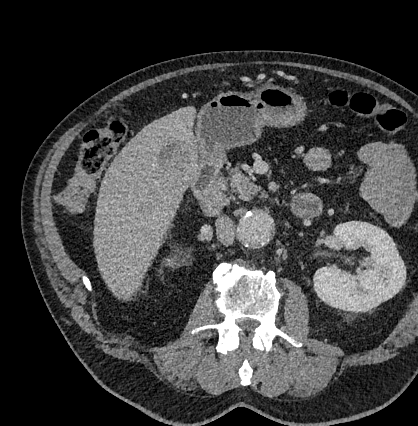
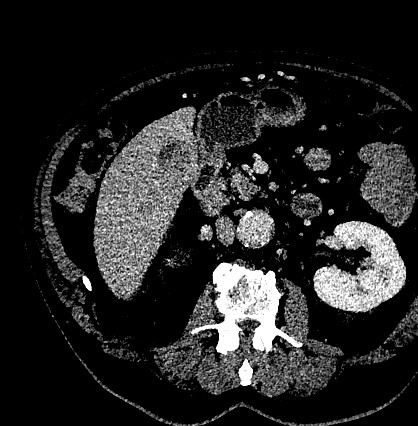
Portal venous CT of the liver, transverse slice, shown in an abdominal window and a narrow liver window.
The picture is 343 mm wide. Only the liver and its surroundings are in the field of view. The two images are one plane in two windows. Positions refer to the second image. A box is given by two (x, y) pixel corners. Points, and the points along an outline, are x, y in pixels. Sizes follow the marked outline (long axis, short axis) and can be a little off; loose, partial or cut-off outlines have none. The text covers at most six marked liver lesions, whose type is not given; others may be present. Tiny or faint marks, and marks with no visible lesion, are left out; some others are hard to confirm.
Findings: There is a rounded hypoattenuating lesion in the liver, measuring about 28 x 26 mm. It is hypoattenuating to the liver parenchyma by about 30 HU (55 versus 85 HU). Location on the image: (158, 140)-(190, 170).
IMPRESSION: Rounded hypoattenuating lesion, 2.8 cm, in the liver.